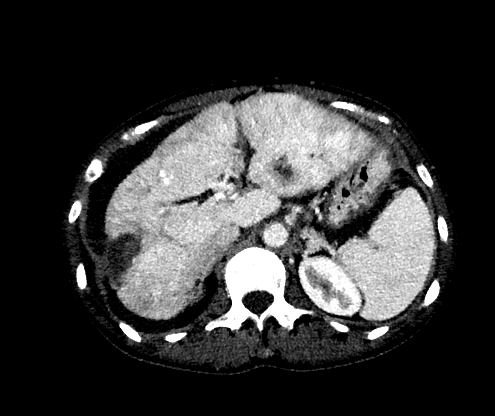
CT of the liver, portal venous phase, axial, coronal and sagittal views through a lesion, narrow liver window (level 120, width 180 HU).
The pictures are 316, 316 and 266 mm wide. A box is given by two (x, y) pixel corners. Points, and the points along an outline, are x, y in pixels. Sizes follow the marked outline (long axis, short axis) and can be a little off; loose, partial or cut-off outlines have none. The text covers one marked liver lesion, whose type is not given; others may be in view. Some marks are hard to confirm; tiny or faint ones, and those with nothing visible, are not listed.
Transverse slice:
Ovoid hypoattenuating focal lesion in the liver, about 19 x 15 mm. Its attenuation is about 100 HU; the adjacent liver is about 170 HU. Its bounding box is (270, 156)-(295, 185).
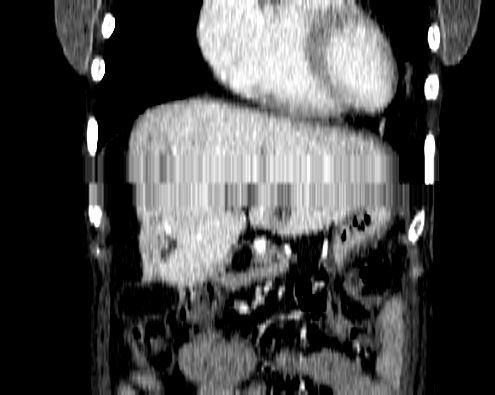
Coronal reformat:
It lies at (284, 197).
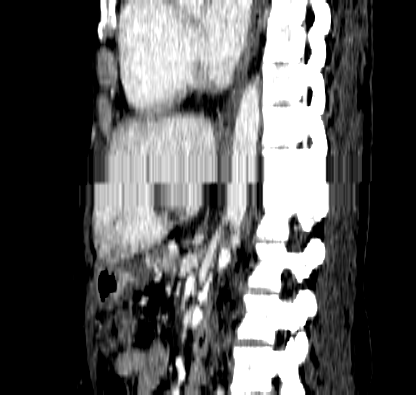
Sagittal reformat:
29 x 23 mm. Its bounding box is (154, 183)-(185, 224).
Conclusion: Ovoid hypoattenuating focal lesion in the liver.